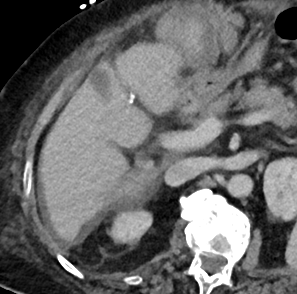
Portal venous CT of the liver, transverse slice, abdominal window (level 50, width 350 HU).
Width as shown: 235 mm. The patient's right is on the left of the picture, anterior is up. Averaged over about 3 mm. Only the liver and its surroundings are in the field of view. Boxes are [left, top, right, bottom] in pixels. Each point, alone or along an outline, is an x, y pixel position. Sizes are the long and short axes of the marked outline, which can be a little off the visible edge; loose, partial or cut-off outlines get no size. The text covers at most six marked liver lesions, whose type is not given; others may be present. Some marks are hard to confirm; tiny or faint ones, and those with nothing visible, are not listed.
Description: Ovoid hypoattenuating, poorly enhancing focal lesion in the right liver lobe, about 2.7 x 1.7 cm. It measures about 45 HU against about 95 HU in the liver around it. Position: [89, 70, 111, 101].
Impression: Ovoid hypoattenuating, poorly enhancing focal lesion, 2.7 cm, in the right liver lobe.